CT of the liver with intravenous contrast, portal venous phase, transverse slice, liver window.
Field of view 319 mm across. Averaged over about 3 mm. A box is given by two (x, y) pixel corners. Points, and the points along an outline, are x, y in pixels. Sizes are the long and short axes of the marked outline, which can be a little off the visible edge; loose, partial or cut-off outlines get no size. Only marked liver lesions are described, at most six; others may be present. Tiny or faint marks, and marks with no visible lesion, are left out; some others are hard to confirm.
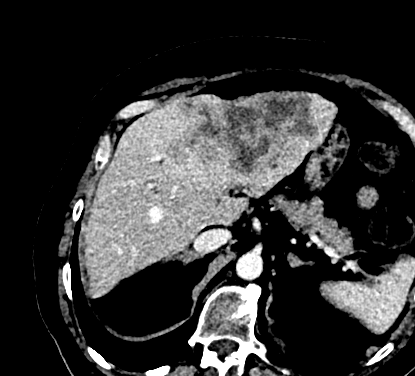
This slice shows a large lobulated hypoattenuating mass in the left liver lobe, subcapsular. It measures about 65 HU against about 100 HU in the liver around it. It is partially enhancing, ranging from about 35 to 95 HU. Its outline is notched, as when neighboring lesions touch. It lies at (268, 129).